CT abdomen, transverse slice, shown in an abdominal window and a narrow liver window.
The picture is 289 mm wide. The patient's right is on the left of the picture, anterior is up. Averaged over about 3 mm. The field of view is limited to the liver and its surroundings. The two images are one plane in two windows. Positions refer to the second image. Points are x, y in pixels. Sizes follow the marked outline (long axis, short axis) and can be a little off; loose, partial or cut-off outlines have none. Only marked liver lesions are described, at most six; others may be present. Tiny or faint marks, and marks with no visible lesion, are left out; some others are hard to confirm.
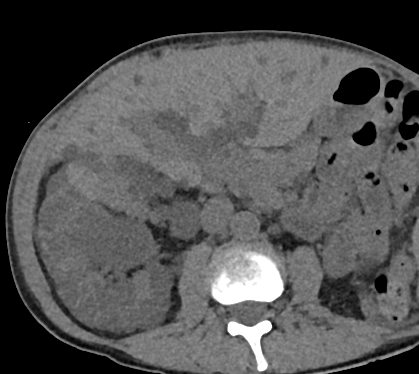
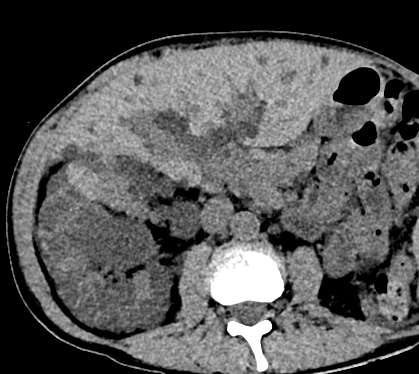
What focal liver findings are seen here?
This slice shows six marked areas, which belong to five liver lesions. (1a) Large hypoattenuating part in the liver, at (166, 135). (2) 1.1 x 0.9 cm hypoattenuating focal lesion in the right lobe, at (70, 151). (3) 0.7 cm hypoattenuating focal lesion in the liver, at (137, 79). (1b) Hypoattenuating part in the left hepatic lobe, at (288, 76). (4) Hypoattenuating focal lesion, 0.5 cm, in the left lobe, at (261, 60). (5) 0.5 cm hypoattenuating focal lesion in the left liver lobe, at (324, 60). Lesions 3, 4 and 5 are too small to characterize.
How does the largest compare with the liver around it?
Part 1a's attenuation is about 30 HU; the adjacent liver is about 55 HU. It may consist of adjoining lesions.